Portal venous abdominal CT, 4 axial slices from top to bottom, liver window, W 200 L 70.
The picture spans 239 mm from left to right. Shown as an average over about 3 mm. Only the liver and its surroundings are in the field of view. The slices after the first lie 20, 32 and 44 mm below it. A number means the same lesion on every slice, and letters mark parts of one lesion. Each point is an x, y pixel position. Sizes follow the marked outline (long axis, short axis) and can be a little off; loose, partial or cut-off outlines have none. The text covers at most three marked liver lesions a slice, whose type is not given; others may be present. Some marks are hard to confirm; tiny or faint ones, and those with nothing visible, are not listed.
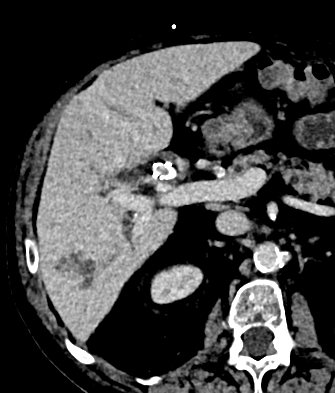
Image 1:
(1) Hypoattenuating lesion in the right hepatic lobe, toward the back, about 30 x 20 mm. It is hypoattenuating to the liver parenchyma by about 45 HU (60 versus 105 HU). It enhances only in part, measuring from about 35 to 90 HU.
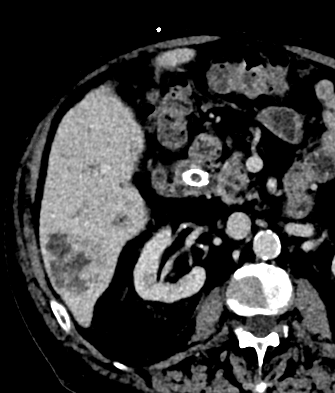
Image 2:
(1) This slice shows a hypoattenuating mass in the right lobe. It measures about 60 HU against about 105 HU in the liver around it. It enhances only in part, measuring from about 25 to 100 HU. It lies at (73, 263).
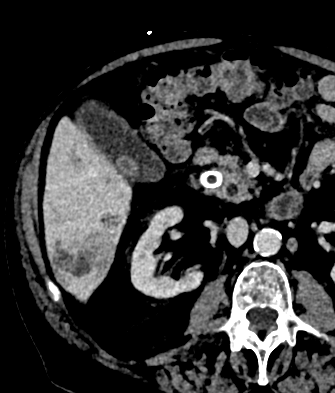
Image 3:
(1) There is a hypoattenuating lesion in the right liver lobe, subcapsular. Its attenuation is about 65 HU; the adjacent liver is about 105 HU. It is partially enhancing, ranging from about 30 to 95 HU. Location on the image: (91, 253).
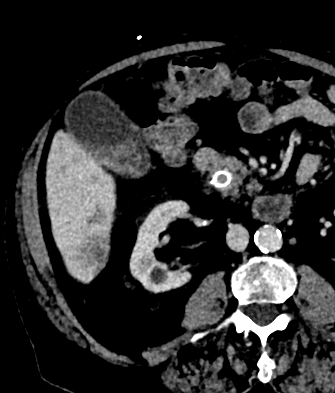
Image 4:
(1) There is a hypoattenuating lesion in the right lobe, subcapsular, measuring about 28 x 23 mm. Its attenuation is about 70 HU; the adjacent liver is about 105 HU.
IMPRESSION: The scan holds one marked liver lesion in the right lobe.